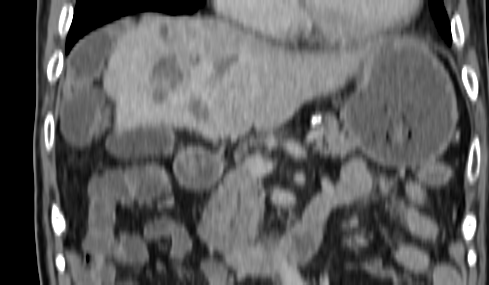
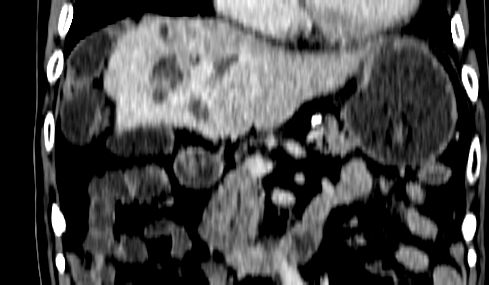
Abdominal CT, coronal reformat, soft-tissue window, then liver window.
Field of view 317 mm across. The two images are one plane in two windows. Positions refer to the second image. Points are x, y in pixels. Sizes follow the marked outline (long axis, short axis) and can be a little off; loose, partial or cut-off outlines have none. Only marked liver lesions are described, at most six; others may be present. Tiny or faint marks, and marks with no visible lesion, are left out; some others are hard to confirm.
On this image: This plane shows a large lesion in the liver. It lies at (191, 56).
Summary: Large lesion in the liver on this plane.